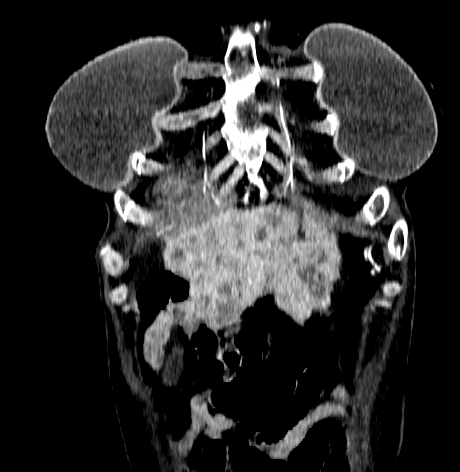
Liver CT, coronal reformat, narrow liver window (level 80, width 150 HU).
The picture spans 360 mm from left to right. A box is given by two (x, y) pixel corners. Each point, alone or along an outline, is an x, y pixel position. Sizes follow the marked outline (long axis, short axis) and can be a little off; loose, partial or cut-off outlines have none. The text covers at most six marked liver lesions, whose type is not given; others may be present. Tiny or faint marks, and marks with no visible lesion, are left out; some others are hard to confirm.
This plane shows five marked liver lesions. (1) Ovoid hypoattenuating lesion, 2.8 x 1.7 cm, in the left hepatic lobe, within (298, 266)-(324, 295). (2) Lobulated hypoattenuating focal lesion mostly in the left hepatic lobe, at (225, 306). (3) Hypoattenuating focal lesion in the left lobe, at (273, 219). (4) Rounded hypoattenuating focal lesion, in the liver, at (177, 254). This plane passes near its edge. (5) 0.9 cm hypoattenuating focal lesion in the left lobe, within (317, 253)-(326, 262). Lesion 5 is too small to characterize. Lesion 1's attenuation is about 70 HU; the adjacent liver is about 100 HU.